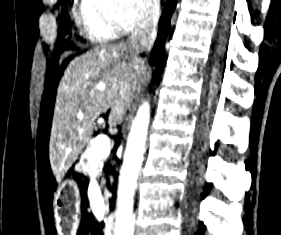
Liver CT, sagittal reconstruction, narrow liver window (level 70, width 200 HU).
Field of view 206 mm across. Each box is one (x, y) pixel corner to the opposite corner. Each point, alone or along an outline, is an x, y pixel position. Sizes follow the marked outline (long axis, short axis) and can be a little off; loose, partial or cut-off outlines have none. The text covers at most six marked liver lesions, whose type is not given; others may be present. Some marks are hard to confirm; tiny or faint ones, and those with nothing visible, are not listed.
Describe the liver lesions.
No focal liver lesion is marked on this plane.